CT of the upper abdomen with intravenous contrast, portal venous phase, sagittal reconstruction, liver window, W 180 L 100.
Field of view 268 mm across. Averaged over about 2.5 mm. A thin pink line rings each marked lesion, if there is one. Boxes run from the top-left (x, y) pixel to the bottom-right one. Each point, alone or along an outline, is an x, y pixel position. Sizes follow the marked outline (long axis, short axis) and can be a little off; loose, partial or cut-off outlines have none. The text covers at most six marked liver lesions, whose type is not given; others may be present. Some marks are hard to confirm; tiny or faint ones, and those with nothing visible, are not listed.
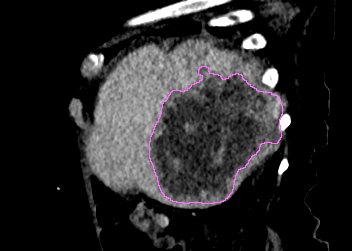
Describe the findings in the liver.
A hypoattenuating lesion is seen in the right liver lobe; it measures about 11.4 x 8.2 cm on this plane.
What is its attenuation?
Its attenuation is about 50 HU; the adjacent liver is about 105 HU. It is partially enhancing, ranging from about 30 to 85 HU.